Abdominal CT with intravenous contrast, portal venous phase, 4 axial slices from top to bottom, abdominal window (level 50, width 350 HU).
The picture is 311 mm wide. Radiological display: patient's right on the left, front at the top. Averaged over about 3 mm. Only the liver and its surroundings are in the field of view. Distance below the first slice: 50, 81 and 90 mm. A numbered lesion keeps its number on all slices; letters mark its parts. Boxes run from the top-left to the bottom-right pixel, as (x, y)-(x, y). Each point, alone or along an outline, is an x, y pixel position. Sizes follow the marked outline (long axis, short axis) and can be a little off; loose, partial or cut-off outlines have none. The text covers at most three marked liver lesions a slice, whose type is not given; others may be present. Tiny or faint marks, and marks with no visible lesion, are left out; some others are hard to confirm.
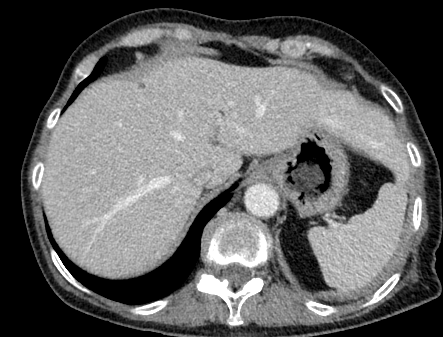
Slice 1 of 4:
(1) This slice shows a hypoattenuating lesion in the liver, about 0.5 cm. At this size it is too small to characterize. Location on the image: (139, 83)-(144, 88).
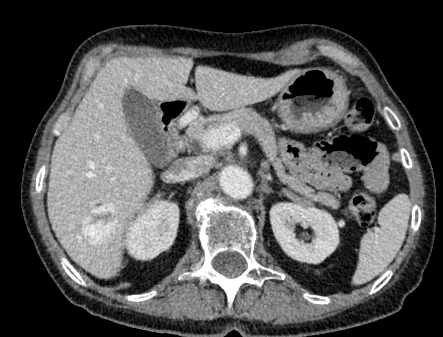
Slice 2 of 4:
(2) Rounded heterogeneously enhancing mass in the right liver lobe, posteriorly, about 3.3 x 2.9 cm. It ranges from about 85 to 185 HU. It lies within (81, 205)-(119, 245).
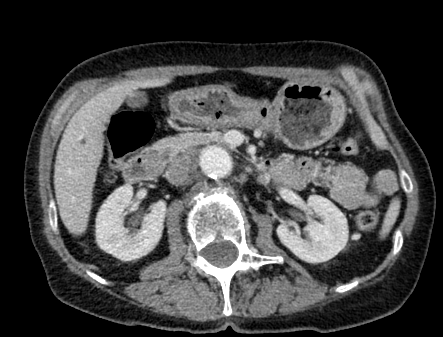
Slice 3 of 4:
(3) Hypoattenuating lesion in the right hepatic lobe, about 0.5 cm. At this size it is too small to characterize. Location on the image: (80, 138)-(86, 144).
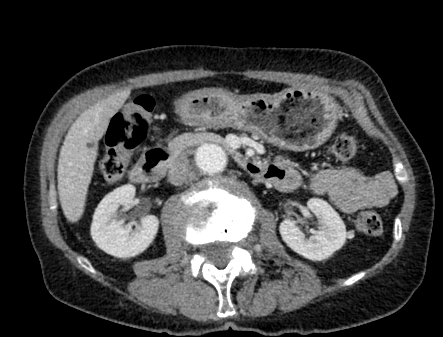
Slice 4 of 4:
(4) A hypoattenuating lesion is seen in the right hepatic lobe; it measures about 0.6 cm on this slice. At this size it is too small to characterize. Its bounding box is (86, 142)-(94, 148).
IMPRESSION: Four marked liver lesions are seen on these slices. The largest spans 27 mm transverse, 33 mm anteroposterior and 23 mm craniocaudal, volume about 8.1 mL.